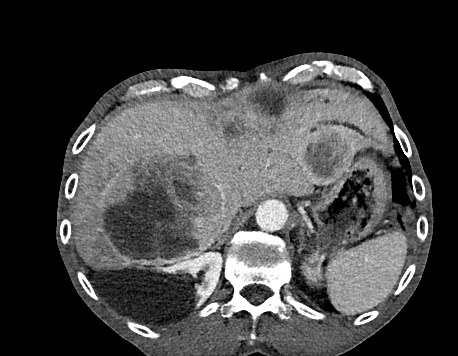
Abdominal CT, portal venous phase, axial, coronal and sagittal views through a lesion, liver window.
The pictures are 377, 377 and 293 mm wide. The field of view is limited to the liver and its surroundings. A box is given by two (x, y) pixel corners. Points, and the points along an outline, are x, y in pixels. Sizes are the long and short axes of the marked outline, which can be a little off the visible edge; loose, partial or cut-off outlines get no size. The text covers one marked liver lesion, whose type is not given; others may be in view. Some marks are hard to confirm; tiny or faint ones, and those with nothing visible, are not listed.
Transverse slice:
A round hypoattenuating lesion is seen in the left lobe; it measures about 40 x 34 mm on this slice. It is hypoattenuating to the liver parenchyma by about 30 HU (65 versus 95 HU). Its edge follows (330, 132) (336, 133) (347, 144) (348, 154) (343, 166) (334, 175) (328, 178) (321, 178) (316, 176) (308, 167) (305, 161) (305, 153) (308, 145) (311, 142) (315, 141) (322, 134).
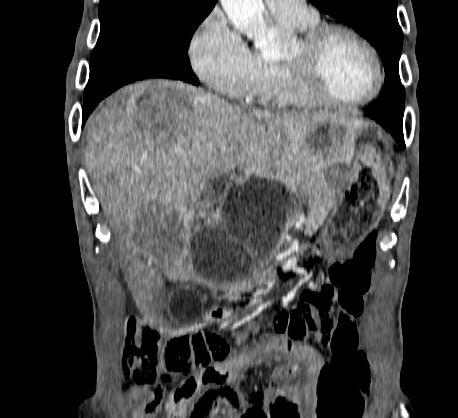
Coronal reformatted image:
Location on the image: (328, 140).
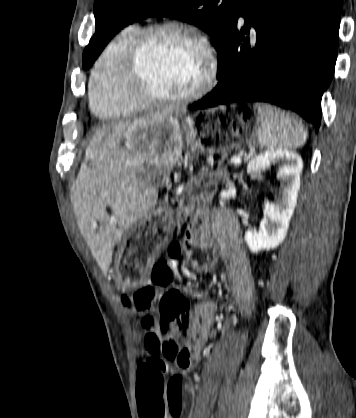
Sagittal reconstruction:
It lies at (155, 140).
Summary: Round hypoattenuating lesion in the left lobe.